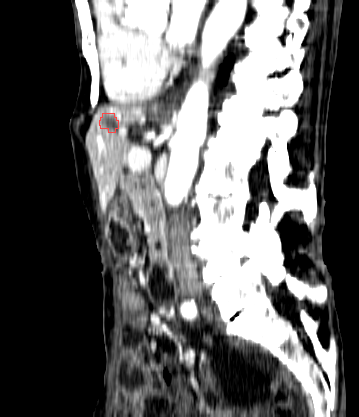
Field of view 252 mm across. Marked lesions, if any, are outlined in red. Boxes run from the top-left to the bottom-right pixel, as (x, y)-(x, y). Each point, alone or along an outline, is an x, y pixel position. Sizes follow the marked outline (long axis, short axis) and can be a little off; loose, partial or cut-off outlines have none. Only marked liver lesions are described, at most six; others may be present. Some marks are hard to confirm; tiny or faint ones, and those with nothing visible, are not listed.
CT of the upper abdomen, sagittal reformat, liver window, W 180 L 100.
- Findings: This plane shows a hypoattenuating focal lesion in the left hepatic lobe, about 14 by 12 mm.
- Appearance: It is hypoattenuating to the liver parenchyma by about 50 HU (85 versus 135 HU).
- Impression: Hypoattenuating focal lesion in the left hepatic lobe, up to 1.4 cm here.